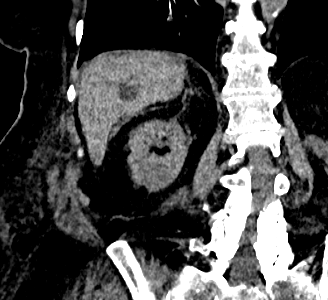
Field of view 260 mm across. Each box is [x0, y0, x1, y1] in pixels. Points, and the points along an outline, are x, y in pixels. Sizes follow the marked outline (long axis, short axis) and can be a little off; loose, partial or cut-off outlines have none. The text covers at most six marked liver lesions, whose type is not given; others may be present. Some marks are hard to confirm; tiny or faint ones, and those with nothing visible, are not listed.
CT of the upper abdomen, coronal reconstruction, liver window, W 200 L 40.
Findings: There is a rounded hypoattenuating focal lesion in the right hepatic lobe, measuring about 1.8 x 1.7 cm. Its attenuation is about 5 HU; the adjacent liver is about 55 HU. Its bounding box is [118, 81, 138, 100].
Impression: Rounded hypoattenuating focal lesion in the right hepatic lobe, 1.8 cm on this plane.